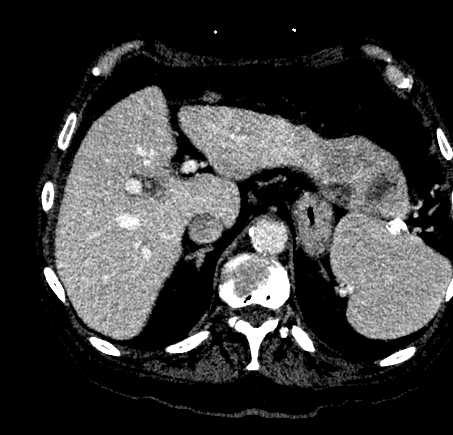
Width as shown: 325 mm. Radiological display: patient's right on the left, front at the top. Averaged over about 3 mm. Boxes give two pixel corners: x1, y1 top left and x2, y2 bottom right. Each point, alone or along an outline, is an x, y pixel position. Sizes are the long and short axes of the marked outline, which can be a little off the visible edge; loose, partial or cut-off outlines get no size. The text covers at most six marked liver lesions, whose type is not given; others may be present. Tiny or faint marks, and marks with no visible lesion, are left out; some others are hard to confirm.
Abdominal CT, portal venous phase, transverse slice, liver window, W 180 L 100.
Findings: Oval mildly hypoattenuating lesion mainly in the left lobe, subcapsular, about 68 by 52 mm. Its attenuation is about 100 HU; the adjacent liver is about 115 HU. It enhances unevenly, from about 55 to 125 HU. It lies within x1=323 y1=139 x2=406 y2=216.
Conclusion: Oval mildly hypoattenuating lesion mainly in the left lobe, up to 6.8 cm here.